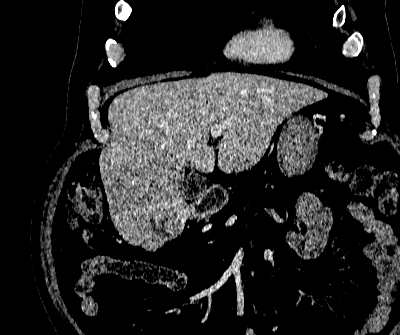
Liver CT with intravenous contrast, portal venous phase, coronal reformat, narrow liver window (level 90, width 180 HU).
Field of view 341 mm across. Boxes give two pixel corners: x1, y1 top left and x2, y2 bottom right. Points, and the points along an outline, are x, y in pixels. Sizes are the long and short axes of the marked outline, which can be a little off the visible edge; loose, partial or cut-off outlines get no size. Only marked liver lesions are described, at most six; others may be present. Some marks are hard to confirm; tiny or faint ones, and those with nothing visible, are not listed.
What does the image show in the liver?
There is a faintly hypoattenuating lesion in the liver, measuring about 2.8 x 2.6 cm.
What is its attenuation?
Its attenuation is about 80 HU; the adjacent liver is about 95 HU. It is partially enhancing, ranging from about 30 to 110 HU.
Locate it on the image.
Outline: 163,207 170,207 174,209 181,220 181,227 179,232 168,237 161,237 155,234 150,228 149,224 155,211.